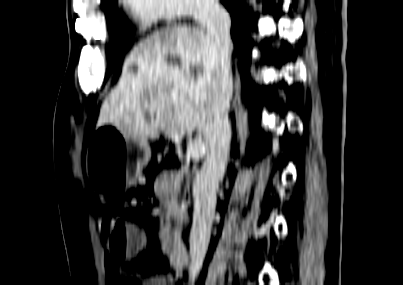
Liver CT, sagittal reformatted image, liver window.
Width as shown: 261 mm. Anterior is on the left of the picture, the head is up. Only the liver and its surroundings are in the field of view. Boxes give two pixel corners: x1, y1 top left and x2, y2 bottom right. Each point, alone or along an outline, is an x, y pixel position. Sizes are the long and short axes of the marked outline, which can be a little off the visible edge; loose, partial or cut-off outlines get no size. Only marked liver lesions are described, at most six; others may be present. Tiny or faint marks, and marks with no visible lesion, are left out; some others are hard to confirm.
One marked liver lesion appears as at least two separate parts on this plane. (1a) Mildly hypoattenuating part, in the liver, at (166, 43). (1b) 1.3 x 1.1 cm hypoattenuating part in the liver, outline 194,62 199,62 199,65 202,66 202,76 197,76 196,80 189,80 189,77 186,76 186,69 188,69 189,66 193,66. Part 1a measures about 90 HU against about 105 HU in the liver around it. It is heterogeneous, ranging from about 55 to 110 HU. It could be a cluster of lesions or two adjacent lesions that have merged.